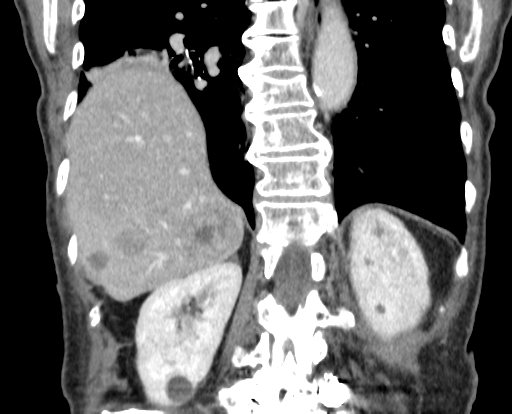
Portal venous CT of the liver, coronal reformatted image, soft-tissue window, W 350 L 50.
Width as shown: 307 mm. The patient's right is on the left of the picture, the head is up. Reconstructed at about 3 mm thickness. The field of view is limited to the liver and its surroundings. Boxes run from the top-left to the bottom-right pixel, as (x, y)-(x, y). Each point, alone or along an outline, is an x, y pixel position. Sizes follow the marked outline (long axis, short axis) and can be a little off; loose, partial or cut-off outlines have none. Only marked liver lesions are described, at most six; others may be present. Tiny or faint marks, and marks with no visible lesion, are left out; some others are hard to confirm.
Three marked liver lesions are seen on this plane. (1) 41 by 31 mm oval hypoattenuating lesion mainly in the right lobe, outline (213, 203) (226, 205) (234, 210) (238, 225) (238, 239) (230, 251) (218, 258) (209, 259) (208, 261) (193, 261) (192, 259) (186, 258) (182, 252) (184, 242) (182, 231) (183, 225) (188, 218) (196, 215). (2) Hypoattenuating focal lesion in the right lobe, at (131, 244). This plane passes near its edge. (3) 12 by 11 mm round poorly enhancing, hypoattenuating lesion in the right lobe, outline (95, 252) (103, 252) (107, 257) (106, 264) (102, 269) (94, 269) (89, 264) (88, 257) (91, 253). Lesion 1 measures about 90 HU against about 110 HU in the liver around it. It shows heterogeneous contrast enhancement, from about 40 to 115 HU.